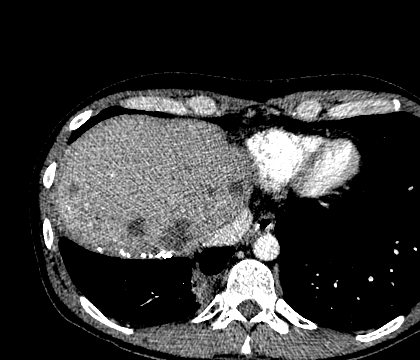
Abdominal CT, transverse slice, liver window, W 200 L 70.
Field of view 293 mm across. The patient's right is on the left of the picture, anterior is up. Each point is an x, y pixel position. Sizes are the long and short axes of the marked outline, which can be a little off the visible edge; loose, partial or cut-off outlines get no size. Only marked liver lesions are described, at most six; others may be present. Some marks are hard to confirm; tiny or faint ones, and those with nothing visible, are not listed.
This slice shows at least five marked liver lesions. (1) 2.6 x 1.9 cm hypoattenuating lesion in the right lobe, posteriorly, at (178, 235). (2) Rounded hypoattenuating focal lesion in the right liver lobe, toward the back, at (136, 227). This slice passes near its upper end. (3) 1.1 x 1.1 cm hypoattenuating focal lesion in the liver, at (236, 188). (4) Hypoattenuating lesion, in the liver, at (211, 191). It is larger on the slices below. (5) 0.6 cm hypoattenuating lesion in the right liver lobe, at (74, 187). Lesion 5 is too small to characterize. Lesion 1 measures about 40 HU against about 80 HU in the liver around it.